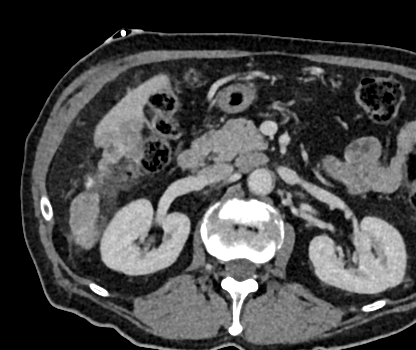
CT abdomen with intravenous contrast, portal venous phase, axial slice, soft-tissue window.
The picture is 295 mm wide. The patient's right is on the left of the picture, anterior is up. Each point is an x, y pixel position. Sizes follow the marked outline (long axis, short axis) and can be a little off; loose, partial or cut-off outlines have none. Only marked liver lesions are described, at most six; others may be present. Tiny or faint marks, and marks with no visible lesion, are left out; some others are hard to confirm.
FINDINGS: This slice shows two marked areas that join into one lesion outside it. (1a) Lobulated part in the right hepatic lobe, abutting the liver capsule, at (126, 138). It is larger on the slices above. (1b) Part, in the right lobe, at (85, 208). It is larger on the slices above. Part 1a enhances unevenly, from about 50 to 105 HU. Its outline is notched, as when neighboring lesions touch.